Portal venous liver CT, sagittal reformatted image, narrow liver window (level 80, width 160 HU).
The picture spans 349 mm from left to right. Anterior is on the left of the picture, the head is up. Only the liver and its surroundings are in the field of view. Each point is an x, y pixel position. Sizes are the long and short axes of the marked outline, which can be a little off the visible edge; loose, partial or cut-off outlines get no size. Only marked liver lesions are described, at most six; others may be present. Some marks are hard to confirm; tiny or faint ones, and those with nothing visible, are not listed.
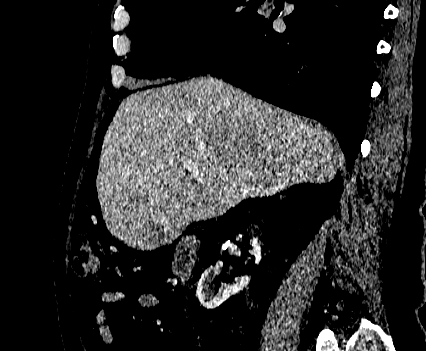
{"findings": "Hypoattenuating lesion in the liver, about 19 x 18 mm.", "appearance": "It measures about 55 HU against about 85 HU in the liver around it.", "position": "It lies at (156, 235).", "impression": "Hypoattenuating lesion, 1.9 cm, in the liver."}